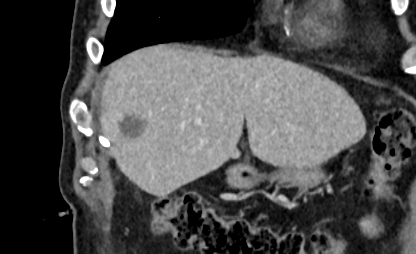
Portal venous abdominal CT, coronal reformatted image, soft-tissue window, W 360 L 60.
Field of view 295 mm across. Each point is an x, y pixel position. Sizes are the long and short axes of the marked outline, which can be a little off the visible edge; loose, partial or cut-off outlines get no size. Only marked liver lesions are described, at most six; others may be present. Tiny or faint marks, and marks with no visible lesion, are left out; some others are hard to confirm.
Findings: This plane shows a hypoattenuating, poorly enhancing lesion in the liver, about 2.0 x 1.8 cm. It is hypoattenuating to the liver parenchyma by about 75 HU (35 versus 110 HU).
Summary: Hypoattenuating, poorly enhancing lesion, 2.0 cm, in the liver.